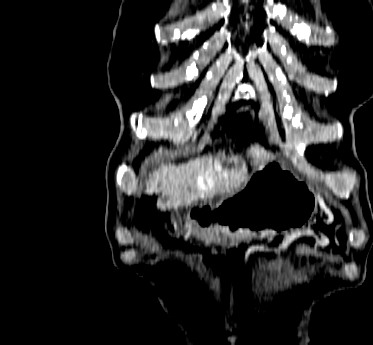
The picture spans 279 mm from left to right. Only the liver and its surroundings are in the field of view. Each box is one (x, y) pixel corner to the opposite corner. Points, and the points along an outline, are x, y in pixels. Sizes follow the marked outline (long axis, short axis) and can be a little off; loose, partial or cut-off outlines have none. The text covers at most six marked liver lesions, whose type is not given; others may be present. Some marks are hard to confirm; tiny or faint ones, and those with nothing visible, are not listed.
Portal venous CT of the liver, coronal reconstruction, liver window, W 160 L 80.
{"findings": "A hyperattenuating mass is seen in the left lobe.", "appearance": "It is hyperattenuating to the liver parenchyma by about 20 HU (120 versus 100 HU). It could be a cluster of lesions or two adjacent lesions that have merged.", "position": "(207, 177).", "impression": "Hyperattenuating mass in the left lobe."}